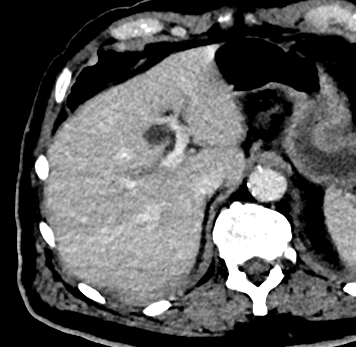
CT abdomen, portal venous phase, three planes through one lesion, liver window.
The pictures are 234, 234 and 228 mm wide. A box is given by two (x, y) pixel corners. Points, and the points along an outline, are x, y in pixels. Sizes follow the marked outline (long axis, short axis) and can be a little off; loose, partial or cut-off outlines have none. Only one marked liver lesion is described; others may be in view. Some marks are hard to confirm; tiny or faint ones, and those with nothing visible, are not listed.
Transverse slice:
There is a hypoattenuating lesion in the right lobe, measuring about 1.7 x 1.4 cm. Its attenuation is about 20 HU; the adjacent liver is about 100 HU. It is well circumscribed. Its edge follows (153, 125) (162, 126) (167, 130) (168, 138) (166, 141) (156, 145) (150, 145) (147, 143) (143, 137) (143, 133) (147, 128).
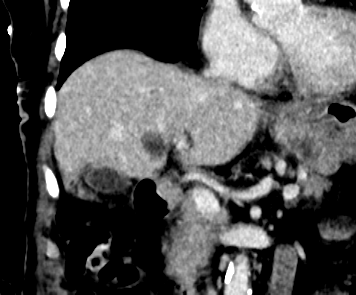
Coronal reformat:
1.9 x 1.5 cm. Outline: (147, 132) (155, 132) (156, 134) (159, 134) (168, 144) (167, 151) (160, 157) (153, 157) (144, 149) (142, 138).
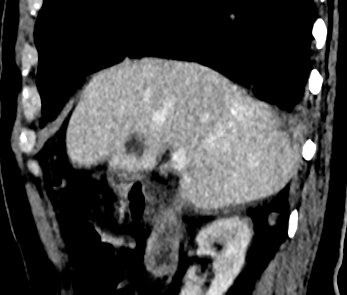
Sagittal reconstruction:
1.7 x 1.4 cm. Its edge follows (133, 132) (138, 132) (145, 138) (144, 151) (138, 157) (136, 155) (128, 154) (125, 146) (129, 135).
IMPRESSION: The lesion has a longest axial diameter of 17 mm over all slices, spans 17 mm from top to bottom and holds about 2 mL.